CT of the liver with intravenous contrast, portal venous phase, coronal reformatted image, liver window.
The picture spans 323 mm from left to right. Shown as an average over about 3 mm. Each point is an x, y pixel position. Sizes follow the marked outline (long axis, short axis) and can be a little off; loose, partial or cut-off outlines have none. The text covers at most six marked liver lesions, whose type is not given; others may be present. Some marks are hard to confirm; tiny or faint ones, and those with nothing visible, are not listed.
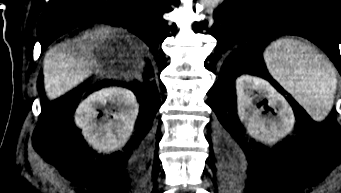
Hypoattenuating, poorly enhancing mass in the right hepatic lobe, subcapsular, about 5.1 x 4.5 cm. Its attenuation is about 40 HU; the adjacent liver is about 100 HU.